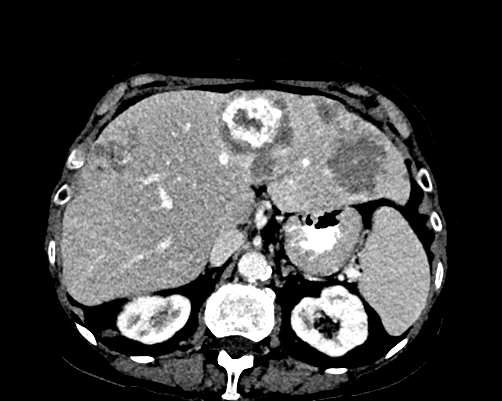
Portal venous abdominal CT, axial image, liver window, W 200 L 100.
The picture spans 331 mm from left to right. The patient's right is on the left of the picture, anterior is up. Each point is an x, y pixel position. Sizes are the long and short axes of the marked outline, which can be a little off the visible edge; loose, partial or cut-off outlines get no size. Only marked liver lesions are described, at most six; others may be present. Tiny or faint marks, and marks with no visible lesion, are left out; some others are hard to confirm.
On this image: Three focal liver lesions are marked on this slice. (1) Mass with heterogeneous contrast enhancement, 63 x 46 mm, in the left hepatic lobe, abutting the liver capsule, at (256, 123). (2) Large lobulated hypoattenuating mass lesion in the left hepatic lobe, at (357, 159). (3) Hypoattenuating lesion mostly in the right hepatic lobe, at (117, 155). This slice passes near its lower end.
Conclusion: Three liver lesions in both lobes on this slice.